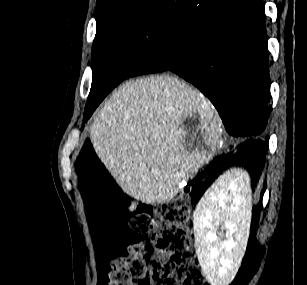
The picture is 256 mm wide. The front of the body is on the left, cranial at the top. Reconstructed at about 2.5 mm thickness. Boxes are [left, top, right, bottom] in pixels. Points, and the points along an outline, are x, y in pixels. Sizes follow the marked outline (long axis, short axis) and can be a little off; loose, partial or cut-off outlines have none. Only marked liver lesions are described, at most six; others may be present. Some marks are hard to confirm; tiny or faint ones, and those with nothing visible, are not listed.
Abdominal CT, sagittal reconstruction, liver window.
Ovoid hypoattenuating lesion in the right hepatic lobe, posteriorly, about 38 by 24 mm. Its attenuation is about 55 HU; the adjacent liver is about 95 HU. Outline: 189,113 197,113 199,115 202,127 209,135 211,140 211,150 207,154 201,154 200,152 195,151 189,152 184,149 182,143 183,132 178,125 182,116.